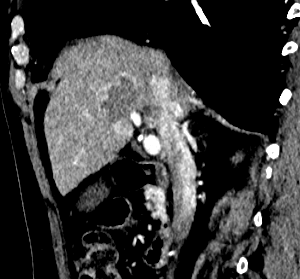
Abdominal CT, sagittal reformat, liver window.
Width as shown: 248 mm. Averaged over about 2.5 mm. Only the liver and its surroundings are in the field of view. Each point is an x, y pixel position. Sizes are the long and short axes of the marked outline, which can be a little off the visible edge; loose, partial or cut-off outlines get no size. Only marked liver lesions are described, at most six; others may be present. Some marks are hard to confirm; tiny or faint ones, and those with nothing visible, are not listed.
Description: There is a lobulated hypoattenuating mass lesion in the liver. It measures about 55 HU against about 80 HU in the liver around it. Its outline is notched, as when neighboring lesions touch. Position: (126, 98).
Conclusion: Lobulated hypoattenuating mass lesion in the liver.